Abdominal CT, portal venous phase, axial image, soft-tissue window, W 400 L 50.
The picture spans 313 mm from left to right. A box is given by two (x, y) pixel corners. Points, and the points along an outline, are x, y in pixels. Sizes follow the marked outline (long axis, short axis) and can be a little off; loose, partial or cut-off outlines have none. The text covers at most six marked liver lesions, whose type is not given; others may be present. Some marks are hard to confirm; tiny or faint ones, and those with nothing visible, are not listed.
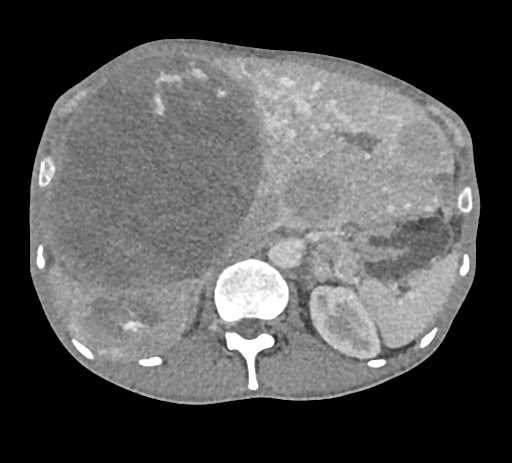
This slice shows at least three marked areas, which belong to at least two liver lesions. (1) Large lobulated hypoattenuating mass in the liver, at (159, 172). (2a) Round hypoattenuating part, 30 by 25 mm, in the left liver lobe, within (397, 123)-(440, 166). (2b) Hypoattenuating part, in the left hepatic lobe, at (447, 185). Lesion 1 measures about 40 HU against about 100 HU in the liver around it. It is partially enhancing, ranging from about 20 to 80 HU. It could be a cluster of lesions or two adjacent lesions that have merged.